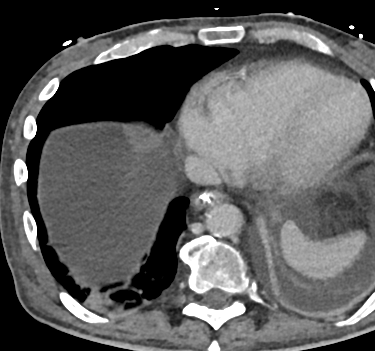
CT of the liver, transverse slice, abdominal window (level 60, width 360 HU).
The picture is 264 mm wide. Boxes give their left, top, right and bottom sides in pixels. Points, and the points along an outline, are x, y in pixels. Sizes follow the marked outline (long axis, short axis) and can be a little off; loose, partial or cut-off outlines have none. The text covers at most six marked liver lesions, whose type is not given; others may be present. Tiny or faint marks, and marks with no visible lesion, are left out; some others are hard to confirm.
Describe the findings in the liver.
There is a focal lesion in the liver. It is larger on the slices below.
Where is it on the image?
Position: (143, 137).